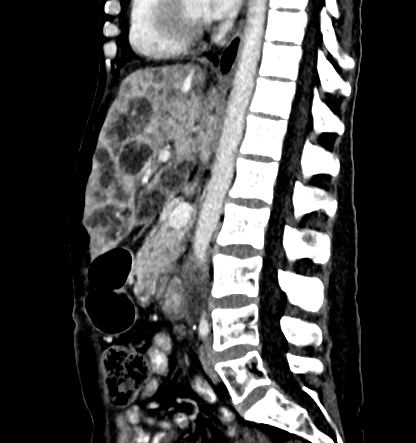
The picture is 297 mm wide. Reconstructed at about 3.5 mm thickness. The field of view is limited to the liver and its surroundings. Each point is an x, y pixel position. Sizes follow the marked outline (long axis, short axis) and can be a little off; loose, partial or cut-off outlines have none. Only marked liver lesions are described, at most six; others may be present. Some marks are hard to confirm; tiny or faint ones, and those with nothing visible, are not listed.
Liver CT, portal venous phase, sagittal reconstruction, narrow liver window (level 90, width 160 HU).
Description: Two focal liver lesions are marked on this plane. (1) Large hypoattenuating mass, mainly in the left lobe, at (127, 154). (2) Slightly hypoattenuating focal lesion, in the left hepatic lobe, at (159, 76). Lesion 1 measures about 60 HU against about 95 HU in the liver around it. It enhances only in part, measuring from about 35 to 100 HU. It may consist of adjoining lesions.
Impression: Two liver lesions in the left lobe on this plane.